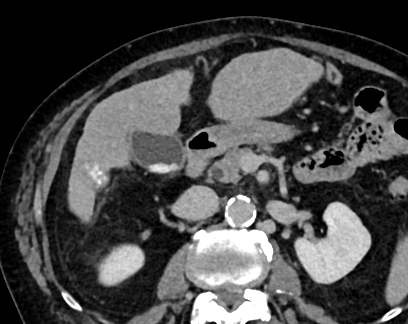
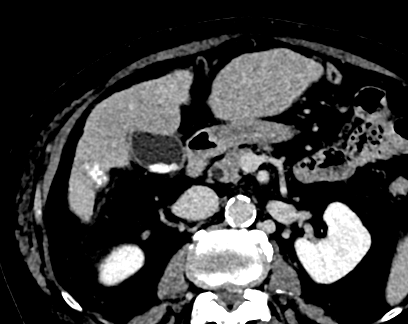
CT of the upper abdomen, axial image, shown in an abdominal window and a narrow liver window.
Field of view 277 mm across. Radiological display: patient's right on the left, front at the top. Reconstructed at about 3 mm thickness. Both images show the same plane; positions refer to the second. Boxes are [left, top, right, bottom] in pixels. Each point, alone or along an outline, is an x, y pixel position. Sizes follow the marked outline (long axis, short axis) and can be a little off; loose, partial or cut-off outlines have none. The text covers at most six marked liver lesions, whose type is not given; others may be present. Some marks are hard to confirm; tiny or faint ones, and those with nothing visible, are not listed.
Hyperattenuating lesion in the right liver lobe. It is hyperattenuating to the liver parenchyma by about 20 HU (120 versus 100 HU). Location on the image: (91, 170).